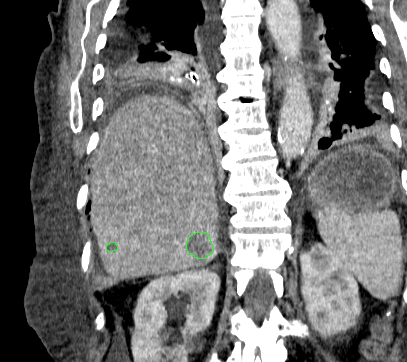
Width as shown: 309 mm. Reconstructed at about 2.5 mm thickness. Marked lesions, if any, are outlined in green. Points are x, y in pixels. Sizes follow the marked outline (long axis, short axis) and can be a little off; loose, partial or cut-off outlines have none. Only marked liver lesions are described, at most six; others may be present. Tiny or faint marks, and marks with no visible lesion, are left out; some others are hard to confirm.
CT abdomen, coronal reformat, liver window, W 200 L 50.
{"findings": "Two marked liver lesions are seen on this plane. (1) Round hypoattenuating lesion, 2.0 x 1.8 cm, mainly in the right lobe, at (199, 244). (2) 0.8 x 0.6 cm hypoattenuating focal lesion in the right hepatic lobe, at (112, 246).", "appearance": "Lesion 1's attenuation is about 50 HU; the adjacent liver is about 70 HU.", "impression": "Multiple liver lesions in the right lobe, up to 2.0 cm here."}